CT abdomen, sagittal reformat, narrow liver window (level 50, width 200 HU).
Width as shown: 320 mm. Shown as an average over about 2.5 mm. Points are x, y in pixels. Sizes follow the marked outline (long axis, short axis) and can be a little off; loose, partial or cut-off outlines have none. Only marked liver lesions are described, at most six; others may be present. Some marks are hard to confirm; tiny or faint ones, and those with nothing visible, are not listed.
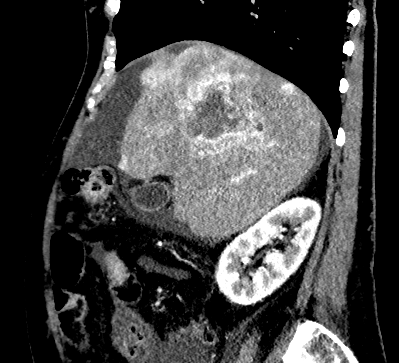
Findings: There are at least five marked areas on this plane; they are parts of at least two liver lesions. (1a) Large lobulated heterogeneous part, in the liver, at (219, 115). (1b) Oval hypoattenuating part, 21 x 12 mm, in the liver, at (197, 63). (2) 9 mm hyperattenuating lesion in the right liver lobe, posteriorly, abutting the liver capsule, at (287, 88). (1c) Hyperattenuating part, in the liver, at (148, 76). (1d) Hypoattenuating part, 5 mm, in the right hepatic lobe, posteriorly, at (259, 126). Part 1a's attenuation is heterogeneous, from about 25 to 125 HU. Its outline is notched, as when neighboring lesions touch.
Conclusion: Multiple liver lesions.